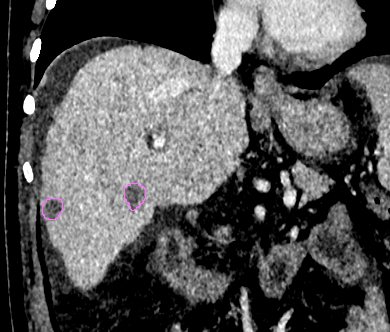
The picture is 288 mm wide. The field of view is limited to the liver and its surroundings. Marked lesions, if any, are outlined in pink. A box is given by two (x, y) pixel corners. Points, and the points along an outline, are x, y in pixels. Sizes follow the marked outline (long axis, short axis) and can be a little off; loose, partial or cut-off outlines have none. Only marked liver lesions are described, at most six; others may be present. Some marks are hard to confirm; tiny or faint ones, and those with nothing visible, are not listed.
Liver CT, coronal reconstruction, liver window.
Findings: Two focal liver lesions are marked on this plane. (1) Hypoattenuating lesion, 1.9 x 1.5 cm, in the right lobe, at (135, 194). (2) 1.6 x 1.4 cm hypoattenuating lesion in the right liver lobe, at (52, 208). Lesion 1 measures about 45 HU against about 85 HU in the liver around it.
Conclusion: Multiple liver lesions in the right lobe, up to 1.9 cm here.